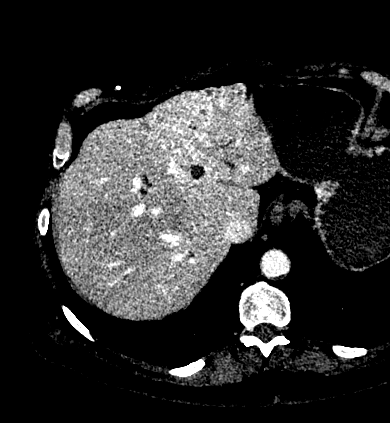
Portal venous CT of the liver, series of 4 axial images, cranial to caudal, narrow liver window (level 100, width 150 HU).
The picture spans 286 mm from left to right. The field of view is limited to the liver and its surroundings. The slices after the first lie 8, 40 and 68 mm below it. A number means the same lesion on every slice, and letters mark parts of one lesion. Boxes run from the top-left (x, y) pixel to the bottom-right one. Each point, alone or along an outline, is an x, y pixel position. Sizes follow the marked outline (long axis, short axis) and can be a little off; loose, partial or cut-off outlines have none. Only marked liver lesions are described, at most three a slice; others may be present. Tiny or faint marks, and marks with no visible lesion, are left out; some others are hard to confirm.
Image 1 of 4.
(1) Hypoattenuating lesion in the liver. Its attenuation is about 40 HU; the adjacent liver is about 125 HU. It is well defined. Location on the image: (197, 171).
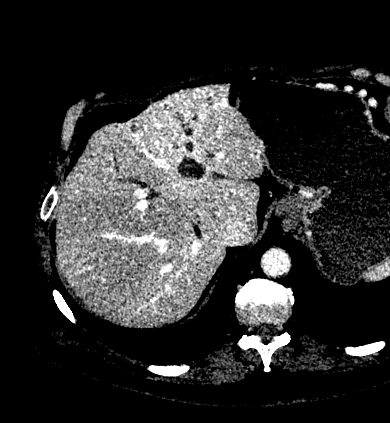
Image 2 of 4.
(1) Hypoattenuating lesion in the liver, about 20 by 14 mm. It is hypoattenuating to the liver parenchyma by about 90 HU (35 versus 125 HU). It is well defined. It lies within (178, 158) to (204, 178).
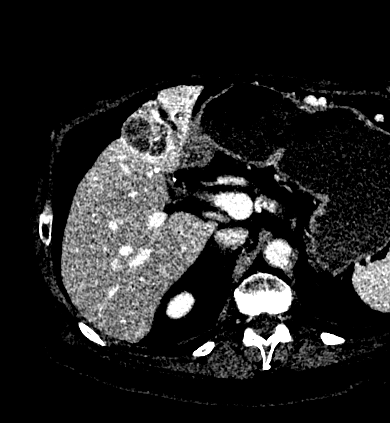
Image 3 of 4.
(2) This slice shows a rounded hypoattenuating mass lesion in the liver, about 35 by 30 mm. It is hypoattenuating to the liver parenchyma by about 50 HU (70 versus 120 HU). It is partially enhancing, ranging from about 35 to 130 HU. Position: (123, 109) to (166, 155).
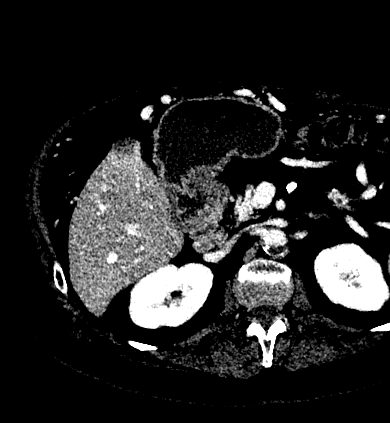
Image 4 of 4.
(3) A hypoattenuating lesion is seen in the right lobe, toward the front; it measures about 16 by 11 mm on this slice. It measures about 65 HU against about 105 HU in the liver around it. Location on the image: (114, 139) to (134, 153).
Impression: These slices show three marked liver lesions. The largest is 3.3 x 3.4 x 2.3 cm in extent (transverse x anteroposterior x craniocaudal), about 10 mL.